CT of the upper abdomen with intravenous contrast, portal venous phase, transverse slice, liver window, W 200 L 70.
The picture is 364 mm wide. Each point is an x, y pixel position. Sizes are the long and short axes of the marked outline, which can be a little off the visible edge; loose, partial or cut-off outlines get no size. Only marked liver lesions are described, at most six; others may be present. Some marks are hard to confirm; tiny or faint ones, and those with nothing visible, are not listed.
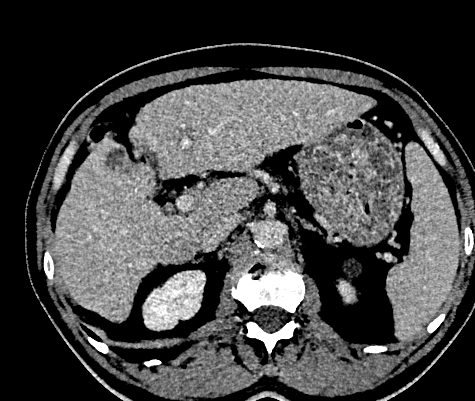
Findings: A hypoattenuating, poorly enhancing focal lesion is seen in the right liver lobe. It is larger on the slices above. Its attenuation is about 45 HU; the adjacent liver is about 95 HU. Position: (115, 159).
Impression: Hypoattenuating, poorly enhancing focal lesion in the right liver lobe on this slice.